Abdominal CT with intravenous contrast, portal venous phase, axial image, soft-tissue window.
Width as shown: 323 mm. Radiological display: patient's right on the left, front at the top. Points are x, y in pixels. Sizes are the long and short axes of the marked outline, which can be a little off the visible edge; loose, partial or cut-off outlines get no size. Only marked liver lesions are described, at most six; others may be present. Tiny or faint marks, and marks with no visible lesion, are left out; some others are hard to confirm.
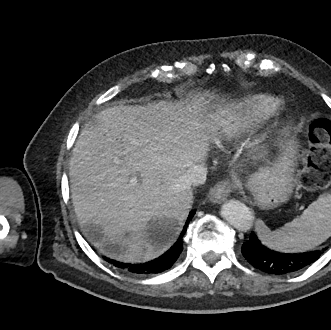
Two marked liver lesions are seen on this slice. (1) Large hypoattenuating lesion mainly in the right lobe, subcapsular, at (157, 233). (2) Hypoattenuating lesion in the right lobe, toward the front, at (92, 123). This slice passes near its upper end. Lesion 1 measures about 25 HU against about 80 HU in the liver around it. It enhances only in part, measuring from about -5 to 65 HU. It could be a cluster of lesions or two adjacent lesions that have merged.